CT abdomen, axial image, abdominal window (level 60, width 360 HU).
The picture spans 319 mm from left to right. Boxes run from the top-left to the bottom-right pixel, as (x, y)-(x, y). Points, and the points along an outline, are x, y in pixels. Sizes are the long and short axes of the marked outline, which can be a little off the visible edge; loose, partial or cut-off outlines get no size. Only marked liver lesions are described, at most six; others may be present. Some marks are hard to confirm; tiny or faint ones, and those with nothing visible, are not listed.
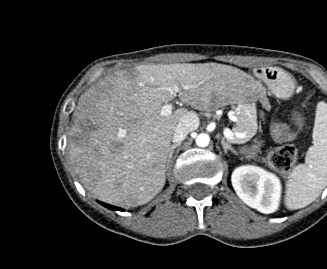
Description: This slice shows five marked areas, which belong to three liver lesions. (1a) Large hypoattenuating part in the right liver lobe, at (93, 122). (2) Hypoattenuating lesion in the liver, at (198, 99). This slice passes near its lower end. (3) Hypoattenuating lesion in the right liver lobe, posteriorly, subcapsular, at (131, 201). (1b) Hypoattenuating part, in the liver, at (129, 74). (1c) 5 mm hypoattenuating part in the right liver lobe, posteriorly, within (115, 183)-(120, 186). Part 1a measures about 80 HU against about 105 HU in the liver around it. Its outline is notched, as when neighboring lesions touch.
Conclusion: Multiple liver lesions. All are hypoattenuating to the liver.